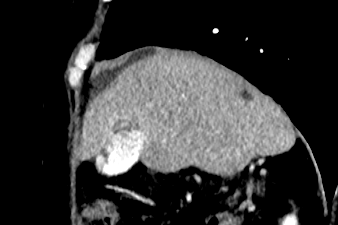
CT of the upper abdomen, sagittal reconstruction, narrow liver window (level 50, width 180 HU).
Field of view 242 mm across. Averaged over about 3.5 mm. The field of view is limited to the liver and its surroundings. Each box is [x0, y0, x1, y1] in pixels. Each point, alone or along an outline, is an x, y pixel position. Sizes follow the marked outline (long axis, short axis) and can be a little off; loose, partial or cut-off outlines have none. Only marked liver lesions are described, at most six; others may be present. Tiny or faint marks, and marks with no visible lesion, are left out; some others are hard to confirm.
- Findings: There is a hypoattenuating focal lesion in the right liver lobe, toward the back, measuring about 11 by 9 mm.
- Appearance: It measures about 15 HU against about 70 HU in the liver around it.
- Position: Its bounding box is [239, 88, 252, 101].
- Impression: Hypoattenuating focal lesion, 1.1 cm, in the right liver lobe.